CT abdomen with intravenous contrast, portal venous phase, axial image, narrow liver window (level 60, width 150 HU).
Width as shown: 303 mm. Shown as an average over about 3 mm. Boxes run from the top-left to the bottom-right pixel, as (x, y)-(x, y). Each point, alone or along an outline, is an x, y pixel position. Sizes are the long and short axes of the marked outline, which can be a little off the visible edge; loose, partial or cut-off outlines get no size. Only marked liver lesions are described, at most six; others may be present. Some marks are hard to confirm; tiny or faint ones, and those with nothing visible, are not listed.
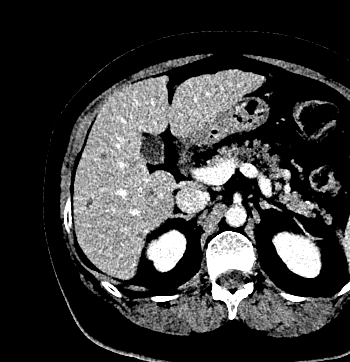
Findings: Two marked liver lesions are seen on this slice. (1) Hypoattenuating lesion, 7 by 4 mm, in the right liver lobe, within (87, 199)-(91, 206). (2) Hypoattenuating lesion, 4 mm, in the right lobe, within (101, 154)-(105, 157). At this size, both are too small to characterize.
IMPRESSION: Multiple liver lesions in the right lobe, up to 7 mm here.